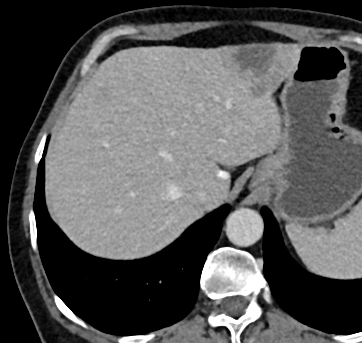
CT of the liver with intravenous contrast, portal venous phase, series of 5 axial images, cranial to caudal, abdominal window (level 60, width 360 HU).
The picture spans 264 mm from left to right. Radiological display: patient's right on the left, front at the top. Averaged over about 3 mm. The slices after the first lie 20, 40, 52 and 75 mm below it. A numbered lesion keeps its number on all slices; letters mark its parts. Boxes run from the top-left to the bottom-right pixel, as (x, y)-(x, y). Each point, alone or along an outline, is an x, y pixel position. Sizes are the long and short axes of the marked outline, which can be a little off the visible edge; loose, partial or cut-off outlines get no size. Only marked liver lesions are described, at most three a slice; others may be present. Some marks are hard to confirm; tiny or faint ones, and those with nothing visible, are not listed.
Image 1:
(1) A hypoattenuating lesion is seen in the left liver lobe, abutting the liver capsule; it measures about 41 by 34 mm on this slice. It measures about 55 HU against about 100 HU in the liver around it. It enhances only in part, measuring from about 20 to 90 HU. Position: (228, 44)-(281, 96).
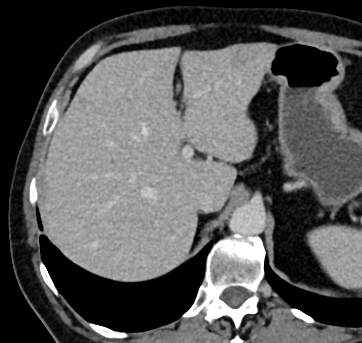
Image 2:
(1) There is a rounded mildly hypoattenuating lesion in the left lobe. It is larger on the slices above. Its attenuation is about 85 HU; the adjacent liver is about 100 HU. Position: (241, 56).
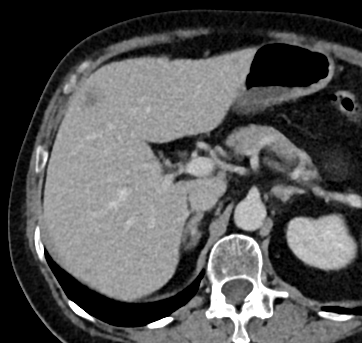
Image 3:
Two marked liver lesions are seen on this slice. (2) Hypoattenuating lesion, 19 by 15 mm, in the right lobe, anteriorly, within (81, 85)-(104, 107). (3) Hypoattenuating lesion in the right liver lobe, posteriorly, at (87, 271). Lesion 2 measures about 70 HU against about 100 HU in the liver around it.
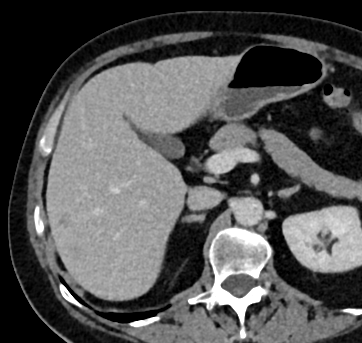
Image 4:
(4) Hypoattenuating lesion in the right liver lobe. This slice passes near its upper end. It lies at (63, 220).
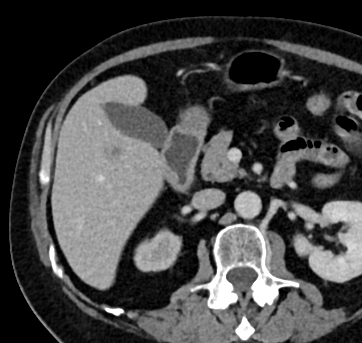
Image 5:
(5) This slice shows a hypoattenuating lesion in the right liver lobe, about 16 by 14 mm. It measures about 80 HU against about 105 HU in the liver around it. It lies within (103, 141)-(123, 160).
Impression: Five marked liver lesions are seen on these slices in both lobes. The largest has a longest axial diameter of 46 mm over all slices, spans 55 mm from top to bottom and holds about 33 mL.